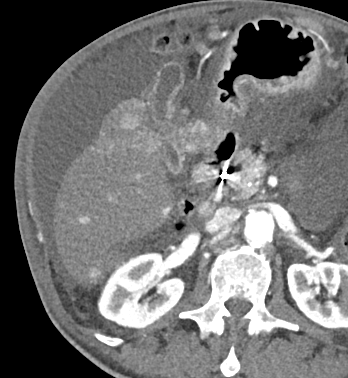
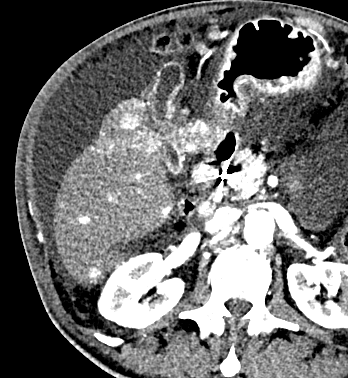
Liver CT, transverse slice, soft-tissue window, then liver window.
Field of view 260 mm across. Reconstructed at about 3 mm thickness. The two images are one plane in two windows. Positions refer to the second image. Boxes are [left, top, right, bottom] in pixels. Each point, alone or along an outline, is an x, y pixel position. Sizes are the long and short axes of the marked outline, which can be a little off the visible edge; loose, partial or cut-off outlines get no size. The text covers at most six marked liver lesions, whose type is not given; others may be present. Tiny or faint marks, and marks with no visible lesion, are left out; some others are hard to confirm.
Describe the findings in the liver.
This slice shows at least four marked liver lesions. (1) Large lobulated hyperattenuating lesion in the liver, at (155, 132). This slice passes near its lower end. (2) Hyperattenuating focal lesion in the right hepatic lobe, at (83, 218). (3) Hyperattenuating lesion, 10 x 9 mm, in the right liver lobe, toward the back, outline 91,269 97,269 100,272 100,276 98,279 92,280 89,277 89,271. (4) 10 x 9 mm round hyperattenuating lesion in the right liver lobe, outline 163,207 169,207 172,210 172,214 170,217 164,218 161,215 161,209.
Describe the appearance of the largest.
Lesion 1 measures about 70 HU against about 50 HU in the liver around it. Its attenuation is heterogeneous, from about 35 to 110 HU. Its outline is notched, as when neighboring lesions touch.